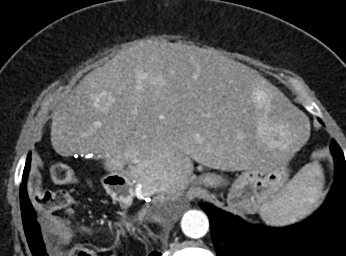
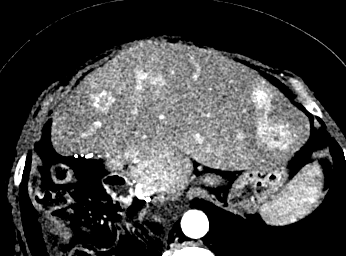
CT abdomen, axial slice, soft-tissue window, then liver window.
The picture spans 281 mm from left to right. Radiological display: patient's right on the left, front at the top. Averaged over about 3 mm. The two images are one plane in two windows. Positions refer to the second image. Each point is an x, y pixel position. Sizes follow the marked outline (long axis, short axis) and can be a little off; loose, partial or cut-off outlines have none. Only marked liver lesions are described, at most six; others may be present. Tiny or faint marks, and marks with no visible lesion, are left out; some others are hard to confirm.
- Findings: Three focal liver lesions are marked on this slice. (1) Hyperattenuating lesion in the liver, at (275, 136). (2) Hyperattenuating lesion, in the liver, at (103, 101). (3) 15 by 12 mm hyperattenuating lesion in the liver, at (262, 98).
- Appearance: Lesion 1 measures about 100 HU against about 75 HU in the liver around it.
- Impression: Three liver lesions on this slice. All are hyperattenuating to the liver.